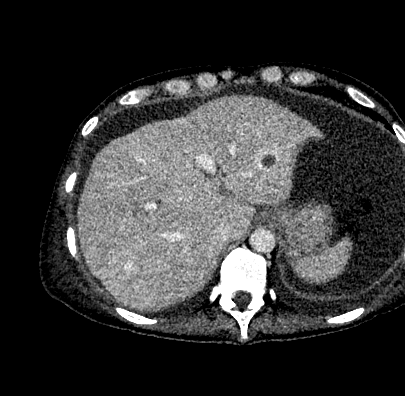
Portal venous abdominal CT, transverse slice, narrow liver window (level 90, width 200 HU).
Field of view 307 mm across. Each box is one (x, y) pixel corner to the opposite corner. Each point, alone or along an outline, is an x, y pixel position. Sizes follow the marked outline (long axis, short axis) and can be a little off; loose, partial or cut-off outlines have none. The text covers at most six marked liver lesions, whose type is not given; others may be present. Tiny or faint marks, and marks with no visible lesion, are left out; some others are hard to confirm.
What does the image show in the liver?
Poorly enhancing, hypoattenuating lesion in the left lobe, about 10 by 9 mm.
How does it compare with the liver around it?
It measures about 45 HU against about 115 HU in the liver around it. It is well circumscribed.
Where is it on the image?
Its edge follows 266,155 271,155 274,158 274,162 269,166 266,166 262,163 262,158.